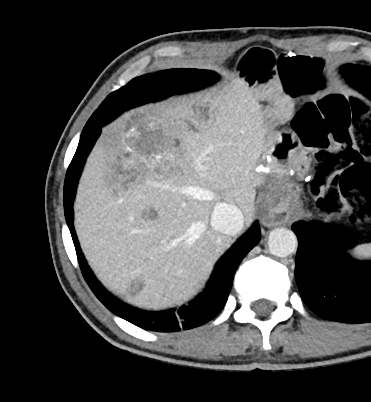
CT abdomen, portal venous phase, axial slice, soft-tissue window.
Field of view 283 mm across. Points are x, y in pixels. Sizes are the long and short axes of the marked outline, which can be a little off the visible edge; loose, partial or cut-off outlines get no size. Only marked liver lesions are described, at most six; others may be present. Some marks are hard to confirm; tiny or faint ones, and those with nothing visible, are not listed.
Four marked liver lesions are seen on this slice. (1) Hypoattenuating lesion, 6.9 x 5.4 cm, mostly in the right hepatic lobe, at (142, 145). (2) Rounded hypoattenuating focal lesion, 1.5 x 1.4 cm, in the liver, at (201, 113). (3) 1.5 x 1.2 cm hypoattenuating focal lesion in the right lobe, toward the back, at (136, 285). (4) Hypoattenuating lesion in the right hepatic lobe, at (151, 214). This slice passes near its lower end. Lesion 1 is hypoattenuating to the liver parenchyma by about 30 HU (85 versus 115 HU). It enhances unevenly, from about 50 to 125 HU.